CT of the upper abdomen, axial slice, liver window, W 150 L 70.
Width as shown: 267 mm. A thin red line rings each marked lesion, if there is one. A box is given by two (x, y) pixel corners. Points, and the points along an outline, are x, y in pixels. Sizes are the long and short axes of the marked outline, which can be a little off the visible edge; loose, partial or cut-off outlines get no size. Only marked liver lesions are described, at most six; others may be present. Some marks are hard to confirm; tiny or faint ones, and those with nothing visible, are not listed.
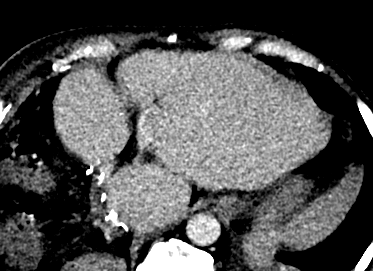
{"findings": "No liver lesion is outlined on this slice."}